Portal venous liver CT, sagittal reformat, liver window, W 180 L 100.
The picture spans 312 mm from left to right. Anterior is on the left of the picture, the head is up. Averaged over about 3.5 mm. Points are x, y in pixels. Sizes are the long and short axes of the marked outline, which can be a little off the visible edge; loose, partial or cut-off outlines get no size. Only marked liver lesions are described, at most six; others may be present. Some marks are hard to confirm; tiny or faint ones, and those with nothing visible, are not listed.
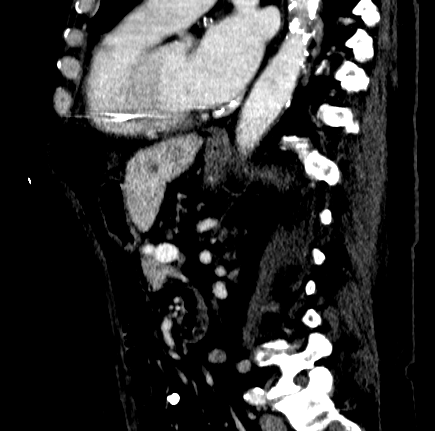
- Findings: This plane shows a hypoattenuating focal lesion in the left liver lobe, about 8 mm. At this size it is too small to characterize.
- Position: It lies at (152, 167).
- Impression: Hypoattenuating focal lesion in the left liver lobe, up to 8 mm here.